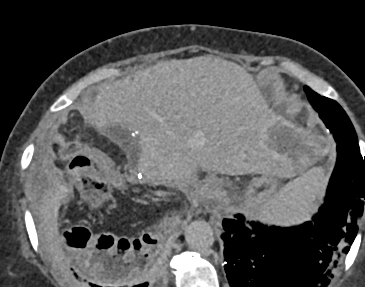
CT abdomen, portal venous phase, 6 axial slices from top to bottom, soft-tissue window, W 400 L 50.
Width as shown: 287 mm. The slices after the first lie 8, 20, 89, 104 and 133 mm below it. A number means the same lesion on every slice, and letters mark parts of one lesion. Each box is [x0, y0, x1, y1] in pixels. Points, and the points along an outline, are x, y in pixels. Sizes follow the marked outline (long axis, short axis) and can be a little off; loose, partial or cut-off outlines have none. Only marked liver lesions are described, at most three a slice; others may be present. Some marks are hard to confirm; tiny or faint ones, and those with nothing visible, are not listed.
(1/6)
(1) There is a poorly enhancing, hypoattenuating lesion in the liver, measuring about 46 by 27 mm. It measures about 45 HU against about 80 HU in the liver around it. Its bounding box is [267, 124, 324, 163].
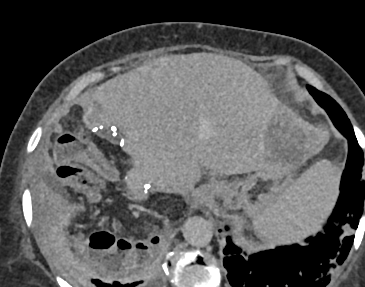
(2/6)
Two focal liver lesions are marked on this slice. (1) Hypoattenuating, poorly enhancing mass in the liver, at (285, 142). (2) Hypoattenuating lesion in the liver, at (97, 107). It is larger on the slices below. Lesion 1 measures about 50 HU against about 80 HU in the liver around it.
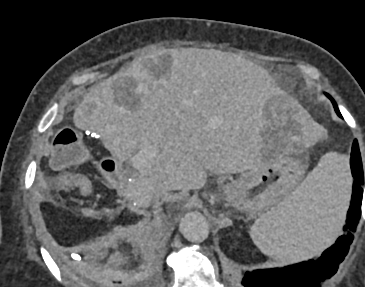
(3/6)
Four focal liver lesions are marked on this slice. (1) 56 by 36 mm poorly enhancing, hypoattenuating mass in the liver, within [260, 95, 304, 164]. (3) Hypoattenuating, poorly enhancing lesion, 30 by 24 mm, in the liver, within [112, 77, 141, 110]. (4) 24 by 19 mm poorly enhancing, hypoattenuating focal lesion in the liver, within [143, 53, 172, 78]. Lesion 1 is hypoattenuating to the liver parenchyma by about 30 HU (50 versus 80 HU).
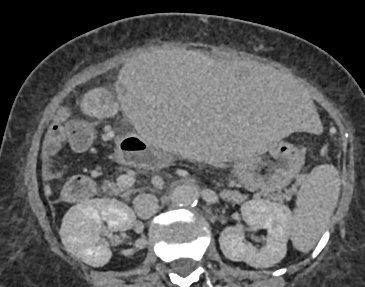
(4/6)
(5) A hypoattenuating lesion is seen in the liver; it measures about 11 by 10 mm on this slice. It is hypoattenuating to the liver parenchyma by about 20 HU (60 versus 80 HU). Location on the image: [235, 66, 248, 79].
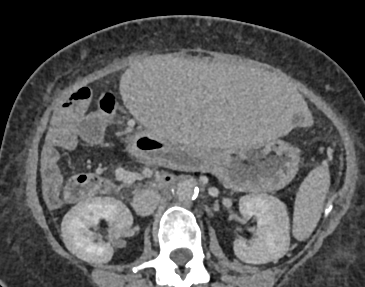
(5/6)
(6) There is a round hypoattenuating focal lesion in the liver, measuring about 11 by 10 mm. It is hypoattenuating to the liver parenchyma by about 45 HU (35 versus 80 HU). It lies within [291, 114, 304, 125].
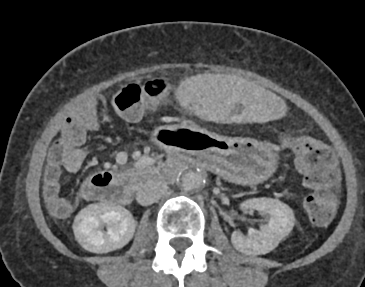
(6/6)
(7) This slice shows a poorly enhancing, hypoattenuating lesion in the liver, about 11 by 9 mm. It measures about 45 HU against about 85 HU in the liver around it. Position: [231, 103, 243, 114].
Conclusion: Seven marked liver lesions are seen on these slices.